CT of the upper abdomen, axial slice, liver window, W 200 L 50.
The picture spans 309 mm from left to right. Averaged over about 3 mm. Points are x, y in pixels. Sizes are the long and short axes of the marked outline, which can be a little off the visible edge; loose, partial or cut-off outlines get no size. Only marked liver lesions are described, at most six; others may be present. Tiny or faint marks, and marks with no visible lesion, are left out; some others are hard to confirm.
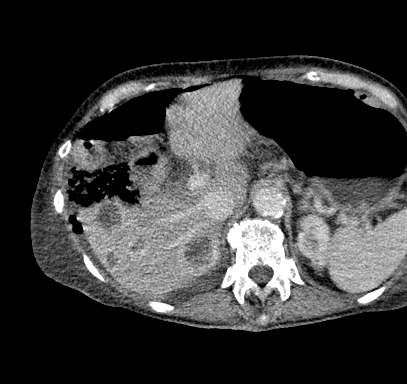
{"findings": "Four focal liver lesions are marked on this slice. (1) Round hypoattenuating lesion, 2.4 x 2.3 cm, mainly in the right lobe, at (199, 251). (2) Rounded hypoattenuating lesion, 2.0 x 1.8 cm, in the right hepatic lobe, at (108, 217). (3) Oval hypoattenuating focal lesion, 1.0 x 0.7 cm, in the right liver lobe, at (111, 259). (4) Hypoattenuating lesion in the right lobe, at (137, 246). This slice passes near its lower end.", "appearance": "Lesion 1's attenuation is about 35 HU; the adjacent liver is about 70 HU.", "impression": "Multiple liver lesions in the right lobe, up to 2.4 cm here. All are hypoattenuating to the liver."}